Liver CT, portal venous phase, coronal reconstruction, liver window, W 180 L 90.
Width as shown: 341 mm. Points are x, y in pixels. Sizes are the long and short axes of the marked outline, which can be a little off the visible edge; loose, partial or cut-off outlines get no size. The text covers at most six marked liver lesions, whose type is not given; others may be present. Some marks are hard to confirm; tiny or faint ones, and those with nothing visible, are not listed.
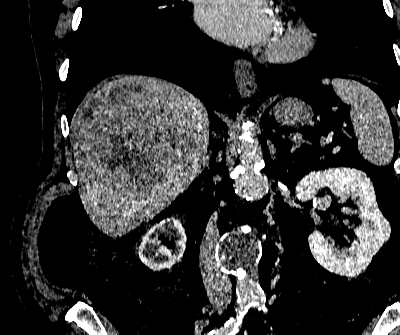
- Findings: One marked liver lesion appears as at least two separate parts on this plane. (1a) Large hypoattenuating part in the right hepatic lobe, at (130, 136). (1b) Hypoattenuating part, in the right hepatic lobe, at (185, 169).
- Appearance: Part 1a is hypoattenuating to the liver parenchyma by about 20 HU (75 versus 95 HU). It is partially enhancing, ranging from about 35 to 105 HU.